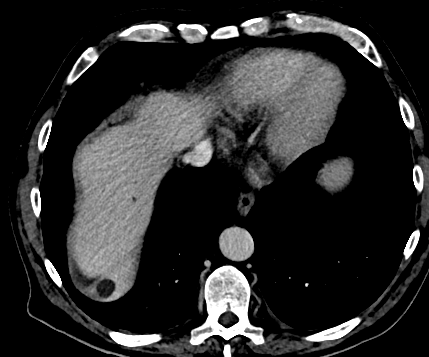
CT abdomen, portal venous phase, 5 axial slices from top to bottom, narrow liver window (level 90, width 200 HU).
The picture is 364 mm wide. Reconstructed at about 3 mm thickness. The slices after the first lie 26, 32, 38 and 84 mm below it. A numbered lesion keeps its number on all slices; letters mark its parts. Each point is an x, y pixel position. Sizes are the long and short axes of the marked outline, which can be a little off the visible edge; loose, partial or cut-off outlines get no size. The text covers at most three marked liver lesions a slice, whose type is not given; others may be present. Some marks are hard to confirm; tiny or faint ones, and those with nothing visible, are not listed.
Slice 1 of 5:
Two marked liver lesions are seen on this slice. (1) 17 by 16 mm hypoattenuating lesion in the right lobe, posteriorly, at (105, 288). (2) Hypoattenuating lesion, 5 mm, in the right lobe, at (134, 199). At this size, lesion 2 is too small to characterize. Lesion 1 measures about 10 HU against about 105 HU in the liver around it. It is well circumscribed.
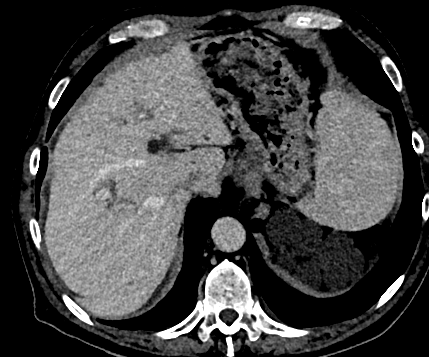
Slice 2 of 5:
(3) This slice shows a hypoattenuating lesion in the liver. It measures about 25 HU against about 100 HU in the liver around it. Position: (163, 143).
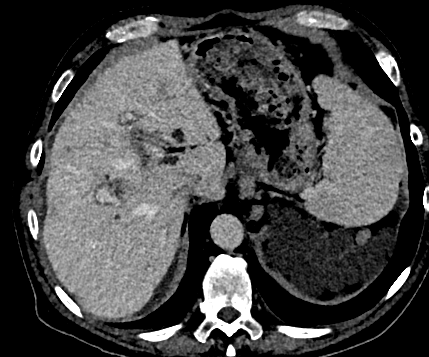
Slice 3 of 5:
(4) There is a hypoattenuating focal lesion in the liver, measuring about 12 by 9 mm. It measures about 10 HU against about 100 HU in the liver around it. Its margin is well defined. It lies at (178, 135).
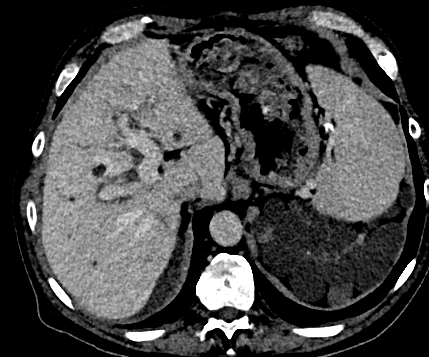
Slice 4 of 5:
This slice shows at least four marked liver lesions. (5) Ovoid hypoattenuating lesion, 13 by 10 mm, in the right liver lobe, at (98, 171). (4) 7 mm hypoattenuating focal lesion in the liver, at (177, 136). (6) Hypoattenuating lesion, 4 mm, in the right liver lobe, at (72, 199). Lesion 6 is too small to characterize. Lesion 5 measures about 15 HU against about 110 HU in the liver around it. It is well defined.
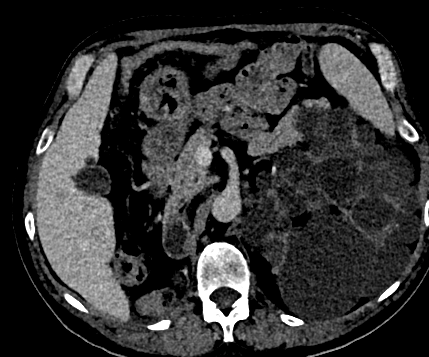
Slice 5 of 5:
(7) There is a hypoattenuating lesion in the right lobe, measuring about 9 mm. Position: (89, 160).
IMPRESSION: The scan holds more than 15 marked liver lesions. The largest by volume has a longest axial diameter of 17 mm over all slices, spans 17 mm from top to bottom and holds about 2.4 mL.